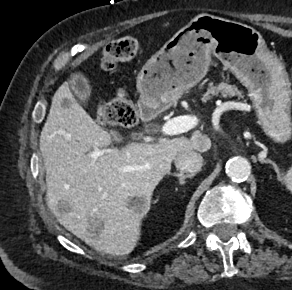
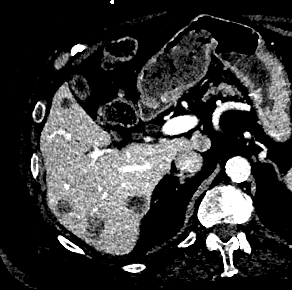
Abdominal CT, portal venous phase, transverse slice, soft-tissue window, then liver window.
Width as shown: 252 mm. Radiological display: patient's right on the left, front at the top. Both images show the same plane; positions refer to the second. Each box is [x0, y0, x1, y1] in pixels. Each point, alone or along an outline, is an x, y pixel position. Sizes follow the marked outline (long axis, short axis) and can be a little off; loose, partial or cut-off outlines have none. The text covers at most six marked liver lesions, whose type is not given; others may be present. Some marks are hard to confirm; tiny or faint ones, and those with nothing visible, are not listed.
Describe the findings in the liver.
This slice shows four marked liver lesions. (1) 2.0 x 1.7 cm hypoattenuating focal lesion in the right liver lobe, toward the back, within [85, 216, 104, 238]. (2) Rounded poorly enhancing, hypoattenuating lesion, 1.8 x 1.5 cm, in the right liver lobe, toward the back, within [126, 195, 146, 212]. (3) Hypoattenuating lesion, 1.4 x 1.2 cm, in the right lobe, toward the back, within [56, 200, 71, 213]. (4) 1.0 x 0.9 cm rounded hypoattenuating lesion in the right lobe, within [61, 98, 71, 108].
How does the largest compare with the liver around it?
Lesion 1 measures about 65 HU against about 110 HU in the liver around it.